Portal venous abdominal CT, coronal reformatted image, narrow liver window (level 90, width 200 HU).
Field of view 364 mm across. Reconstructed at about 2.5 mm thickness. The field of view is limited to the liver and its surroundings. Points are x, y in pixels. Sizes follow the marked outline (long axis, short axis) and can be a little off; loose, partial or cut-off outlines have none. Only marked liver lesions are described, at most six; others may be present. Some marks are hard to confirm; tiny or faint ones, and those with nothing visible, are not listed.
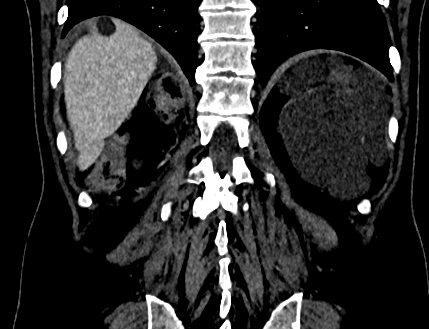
FINDINGS: There is a hypoattenuating lesion in the right hepatic lobe, subcapsular, measuring about 18 by 15 mm. It is hypoattenuating to the liver parenchyma by about 95 HU (10 versus 105 HU). It is well circumscribed.
Summary: Hypoattenuating lesion in the right hepatic lobe, 1.8 cm on this plane.